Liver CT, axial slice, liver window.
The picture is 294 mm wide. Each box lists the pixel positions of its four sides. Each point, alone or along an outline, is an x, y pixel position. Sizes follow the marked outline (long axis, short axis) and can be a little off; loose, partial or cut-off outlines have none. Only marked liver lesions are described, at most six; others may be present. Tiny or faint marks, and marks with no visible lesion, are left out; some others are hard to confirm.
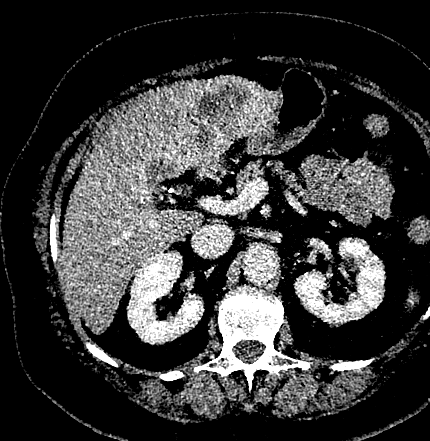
Two focal liver lesions are marked on this slice. (1) Hypoattenuating lesion, in the left lobe, at (224, 112). (2) Hypoattenuating lesion in the liver, at (157, 171). Lesion 1 is hypoattenuating to the liver parenchyma by about 25 HU (45 versus 70 HU). Its attenuation is heterogeneous, from about 10 to 85 HU.